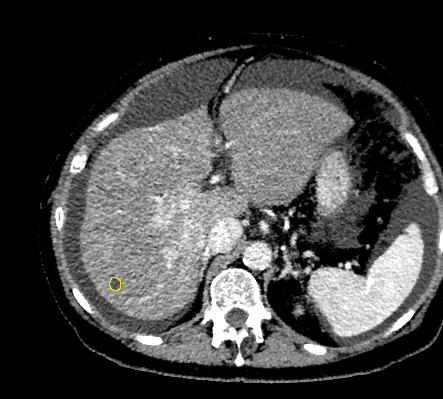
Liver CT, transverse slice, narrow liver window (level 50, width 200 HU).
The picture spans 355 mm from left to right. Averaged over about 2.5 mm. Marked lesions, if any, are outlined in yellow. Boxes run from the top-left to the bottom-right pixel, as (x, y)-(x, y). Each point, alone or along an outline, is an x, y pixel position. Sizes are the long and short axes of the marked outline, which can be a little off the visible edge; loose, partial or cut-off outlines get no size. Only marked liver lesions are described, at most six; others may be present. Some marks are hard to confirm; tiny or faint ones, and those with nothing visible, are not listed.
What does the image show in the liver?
There is a rounded hypoattenuating lesion in the right liver lobe, toward the back, measuring about 10 by 8 mm.
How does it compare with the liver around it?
It is hypoattenuating to the liver parenchyma by about 45 HU (20 versus 65 HU).